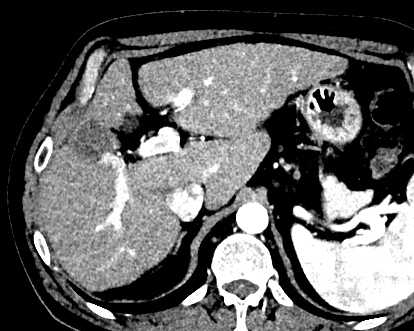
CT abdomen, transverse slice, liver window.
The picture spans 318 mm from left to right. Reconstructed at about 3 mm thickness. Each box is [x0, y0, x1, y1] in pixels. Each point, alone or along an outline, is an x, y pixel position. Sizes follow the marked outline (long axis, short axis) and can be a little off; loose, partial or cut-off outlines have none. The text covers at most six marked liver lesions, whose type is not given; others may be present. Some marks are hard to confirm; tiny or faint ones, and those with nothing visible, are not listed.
Findings: This slice shows a rounded hypoattenuating mass lesion in the right hepatic lobe, about 32 x 31 mm. Its attenuation is about 35 HU; the adjacent liver is about 60 HU. Position: [71, 119, 111, 160].
Summary: Rounded hypoattenuating mass lesion in the right hepatic lobe, up to 3.2 cm here.